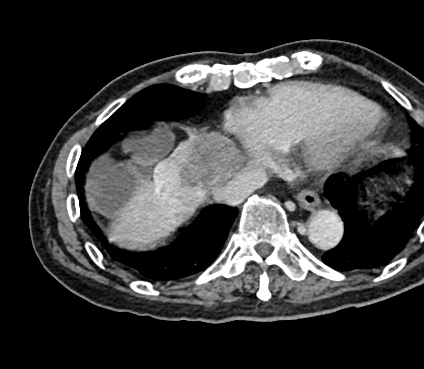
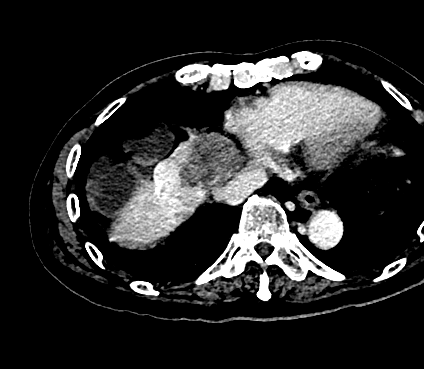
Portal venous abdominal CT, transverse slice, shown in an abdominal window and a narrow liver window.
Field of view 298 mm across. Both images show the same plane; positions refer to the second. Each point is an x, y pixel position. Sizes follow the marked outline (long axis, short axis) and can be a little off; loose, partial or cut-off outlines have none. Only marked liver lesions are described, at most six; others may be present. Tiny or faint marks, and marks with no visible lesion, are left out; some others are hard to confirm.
- Findings: A large lesion is seen mainly in the right lobe, subcapsular.
- Position: It lies at (208, 161).
- Impression: Large lesion mainly in the right lobe on this slice.